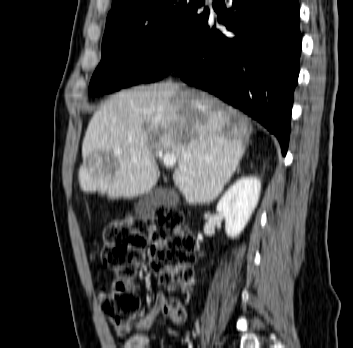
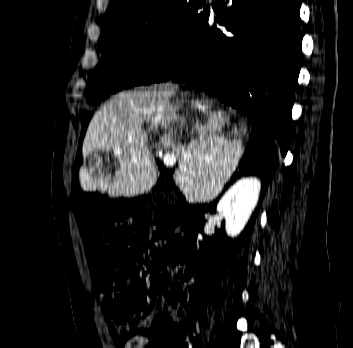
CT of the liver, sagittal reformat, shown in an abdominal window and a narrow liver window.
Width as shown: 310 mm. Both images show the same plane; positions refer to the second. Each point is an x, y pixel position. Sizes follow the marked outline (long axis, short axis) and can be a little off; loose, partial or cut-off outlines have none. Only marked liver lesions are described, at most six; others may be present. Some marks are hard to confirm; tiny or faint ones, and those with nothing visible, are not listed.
One marked liver lesion appears as three separate parts on this plane. (1a) Large hypoattenuating part in the liver, at (187, 104). (1b) Hypoattenuating part, 30 x 21 mm, in the liver, at (96, 162). (1c) Hypoattenuating part, in the right hepatic lobe, at (235, 121). Part 1a's attenuation is about 70 HU; the adjacent liver is about 120 HU. It could be a cluster of lesions or two adjacent lesions that have merged.